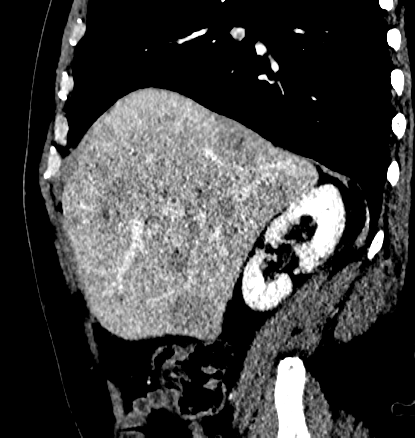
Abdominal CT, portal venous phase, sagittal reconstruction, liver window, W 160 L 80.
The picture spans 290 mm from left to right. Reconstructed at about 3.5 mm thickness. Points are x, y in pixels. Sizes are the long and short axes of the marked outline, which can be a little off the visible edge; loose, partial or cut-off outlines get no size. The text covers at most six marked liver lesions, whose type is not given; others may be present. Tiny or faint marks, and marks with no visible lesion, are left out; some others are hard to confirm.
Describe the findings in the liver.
At least six marked liver lesions are seen on this plane. (1) 32 by 21 mm oval hypoattenuating lesion in the liver, at (190, 311). (2) Lobulated hypoattenuating mass in the liver, at (203, 196). (3) 32 by 22 mm oval faintly hypoattenuating lesion in the liver, at (231, 141). (4) Mildly hypoattenuating mass lesion in the liver, at (115, 191). (5) Rounded hypoattenuating lesion, 19 by 17 mm, in the liver, at (178, 261). (6) Hypoattenuating lesion, in the right liver lobe, at (279, 188). This plane passes near its edge.
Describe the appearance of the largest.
Lesion 1 is hypoattenuating to the liver parenchyma by about 20 HU (80 versus 100 HU).